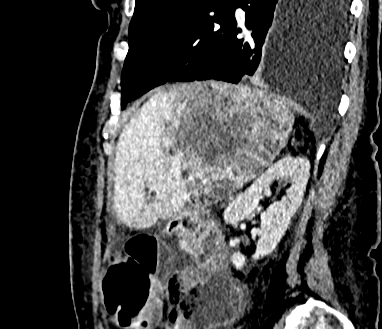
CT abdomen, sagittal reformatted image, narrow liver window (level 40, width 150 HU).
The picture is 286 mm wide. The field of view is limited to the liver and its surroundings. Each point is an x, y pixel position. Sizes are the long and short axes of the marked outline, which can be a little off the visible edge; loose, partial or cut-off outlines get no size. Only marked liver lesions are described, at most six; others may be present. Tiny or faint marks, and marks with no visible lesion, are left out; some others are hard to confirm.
On this image: A large hypoattenuating lesion is seen mainly in the right lobe, abutting the liver capsule. It is hypoattenuating to the liver parenchyma by about 25 HU (45 versus 70 HU). Position: (225, 133).
Summary: Large hypoattenuating lesion mainly in the right lobe.